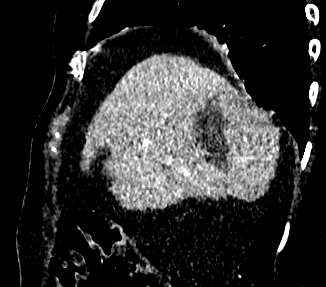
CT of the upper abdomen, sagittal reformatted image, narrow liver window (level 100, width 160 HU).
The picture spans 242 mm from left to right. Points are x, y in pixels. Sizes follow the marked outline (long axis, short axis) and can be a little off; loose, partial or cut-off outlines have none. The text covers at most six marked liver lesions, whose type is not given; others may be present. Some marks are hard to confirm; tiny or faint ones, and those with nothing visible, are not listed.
This plane shows a hypoattenuating mass in the right liver lobe, about 5.6 x 2.6 cm. It measures about 65 HU against about 120 HU in the liver around it. Its margin is well defined.